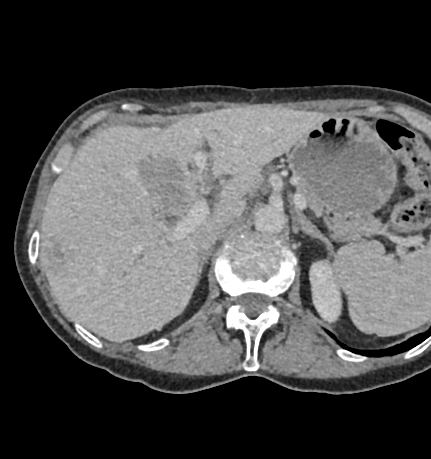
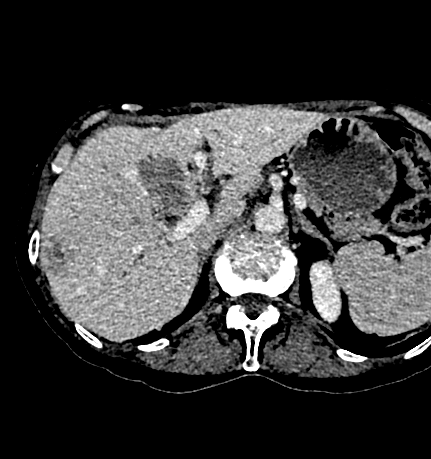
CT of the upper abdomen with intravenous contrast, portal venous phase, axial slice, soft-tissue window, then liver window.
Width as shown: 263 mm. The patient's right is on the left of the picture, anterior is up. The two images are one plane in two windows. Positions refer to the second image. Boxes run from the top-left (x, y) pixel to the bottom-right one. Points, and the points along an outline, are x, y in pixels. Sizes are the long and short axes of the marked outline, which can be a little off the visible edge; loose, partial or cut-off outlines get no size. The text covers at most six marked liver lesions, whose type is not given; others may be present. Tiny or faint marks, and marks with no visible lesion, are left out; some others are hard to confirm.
Description: This slice shows two marked liver lesions. (1) Ovoid hypoattenuating lesion in the liver, at (164, 178). This slice passes near its upper end. (2) Hypoattenuating focal lesion in the right hepatic lobe, at (56, 256). This slice passes near its lower end. Lesion 1 measures about 65 HU against about 100 HU in the liver around it.
Impression: Two liver lesions on this slice.